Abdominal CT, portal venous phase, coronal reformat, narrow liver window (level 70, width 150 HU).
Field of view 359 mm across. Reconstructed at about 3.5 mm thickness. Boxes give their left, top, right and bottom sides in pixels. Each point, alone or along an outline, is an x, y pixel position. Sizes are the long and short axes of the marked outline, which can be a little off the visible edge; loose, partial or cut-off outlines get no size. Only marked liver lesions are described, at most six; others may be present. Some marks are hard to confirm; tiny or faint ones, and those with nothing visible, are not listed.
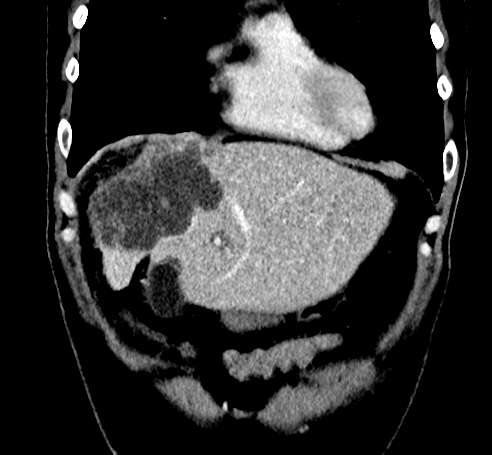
- Findings: This plane shows a large hypoattenuating, poorly enhancing lesion in the liver.
- Appearance: It measures about 35 HU against about 95 HU in the liver around it.
- Position: (155, 200).
- Impression: Large hypoattenuating, poorly enhancing lesion in the liver.